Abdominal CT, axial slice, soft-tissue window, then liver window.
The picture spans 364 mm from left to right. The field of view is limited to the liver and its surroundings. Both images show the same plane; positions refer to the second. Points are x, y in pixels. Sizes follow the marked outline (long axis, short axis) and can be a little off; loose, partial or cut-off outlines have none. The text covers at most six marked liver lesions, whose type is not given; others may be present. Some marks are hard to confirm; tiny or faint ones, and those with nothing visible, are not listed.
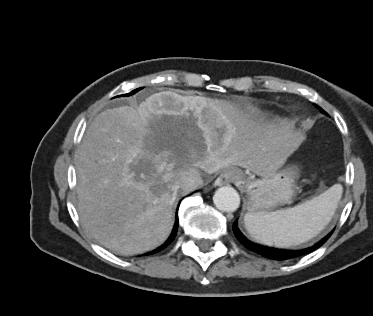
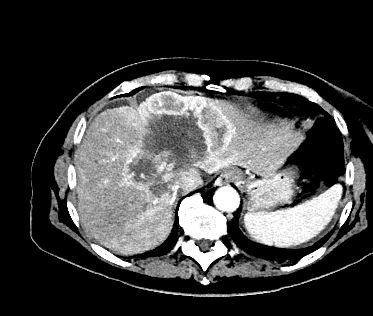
FINDINGS: A lobulated hypoattenuating lesion is seen in the liver; it measures about 109 x 88 mm overall on this slice. It is hypoattenuating to the liver parenchyma by about 30 HU (55 versus 85 HU). It is heterogeneous, ranging from about 20 to 110 HU. Its outline is notched, as when neighboring lesions touch.
IMPRESSION: Lobulated hypoattenuating lesion in the liver, 10.9 cm on this slice.